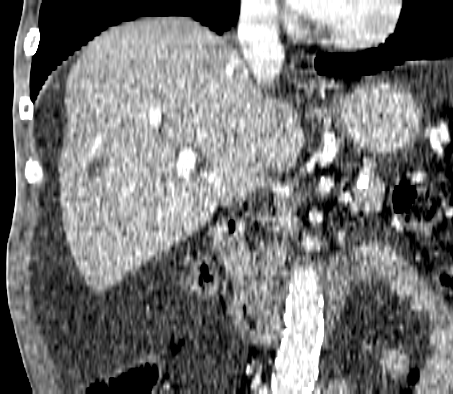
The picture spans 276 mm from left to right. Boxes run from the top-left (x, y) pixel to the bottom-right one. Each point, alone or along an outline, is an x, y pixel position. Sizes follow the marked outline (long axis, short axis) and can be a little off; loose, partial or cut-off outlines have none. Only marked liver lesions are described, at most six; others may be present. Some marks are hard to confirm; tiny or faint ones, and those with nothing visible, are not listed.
Liver CT, portal venous phase, coronal reformat, liver window, W 150 L 50.
Findings: This plane shows a poorly enhancing, hypoattenuating lesion in the right liver lobe, about 16 x 11 mm. It is hypoattenuating to the liver parenchyma by about 40 HU (40 versus 80 HU). It lies within (86, 158) to (108, 176).
Impression: Poorly enhancing, hypoattenuating lesion, 1.6 cm, in the right liver lobe.